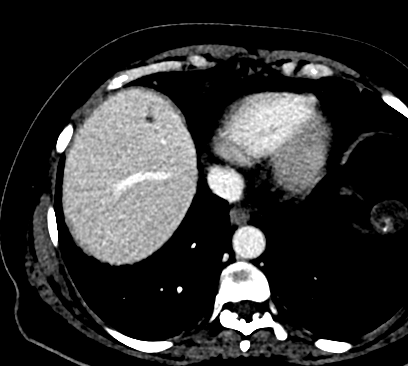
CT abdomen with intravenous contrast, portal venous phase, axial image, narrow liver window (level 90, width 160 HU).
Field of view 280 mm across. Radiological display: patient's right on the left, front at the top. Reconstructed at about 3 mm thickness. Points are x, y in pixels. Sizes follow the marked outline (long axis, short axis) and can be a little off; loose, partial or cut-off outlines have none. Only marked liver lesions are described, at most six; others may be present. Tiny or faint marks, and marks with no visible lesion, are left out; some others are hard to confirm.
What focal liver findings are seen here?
This slice shows a hypoattenuating focal lesion in the liver, about 0.5 cm. It is too small to characterize.
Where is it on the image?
It lies at (149, 118).